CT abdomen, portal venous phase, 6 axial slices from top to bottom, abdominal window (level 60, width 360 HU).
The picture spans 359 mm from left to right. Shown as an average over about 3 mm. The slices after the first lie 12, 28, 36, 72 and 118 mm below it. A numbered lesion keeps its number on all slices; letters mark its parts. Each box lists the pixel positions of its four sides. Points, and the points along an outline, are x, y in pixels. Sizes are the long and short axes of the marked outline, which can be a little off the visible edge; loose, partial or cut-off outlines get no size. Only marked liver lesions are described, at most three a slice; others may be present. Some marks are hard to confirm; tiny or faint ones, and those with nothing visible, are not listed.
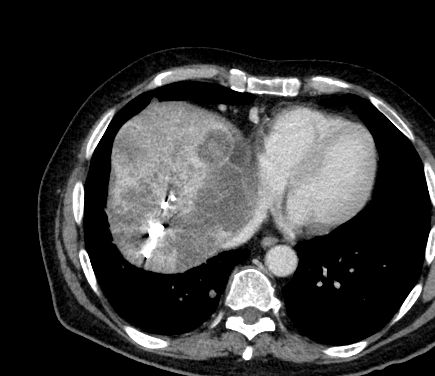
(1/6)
One marked liver lesion appears as two separate parts on this slice. (1a) Large heterogeneous part, in the liver, subcapsular, at (164, 221). (1b) Hypoattenuating part mainly in the right lobe, subcapsular, at (130, 150). Part 1a is heterogeneous, ranging from about 20 to 165 HU. A markedly hyperattenuating focus of over 1000 HU lies within it at (156, 230).
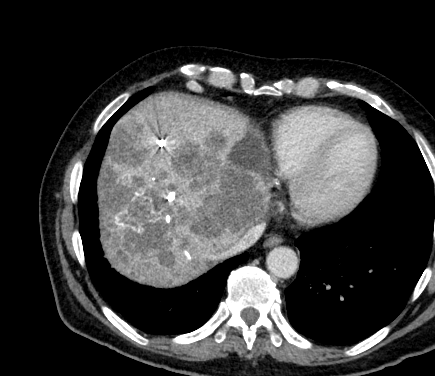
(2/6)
(1) This slice shows a large lobulated hypoattenuating lesion in the liver, subcapsular. Its attenuation is about 70 HU; the adjacent liver is about 115 HU. Its attenuation is heterogeneous, from about 40 to 125 HU. Position: (158, 233).
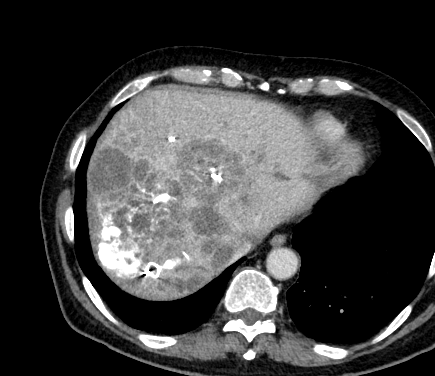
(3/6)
(1) Large heterogeneous lesion in the liver. A markedly hyperattenuating focus of over 300 HU lies within it at (108, 258). Position: (158, 235).
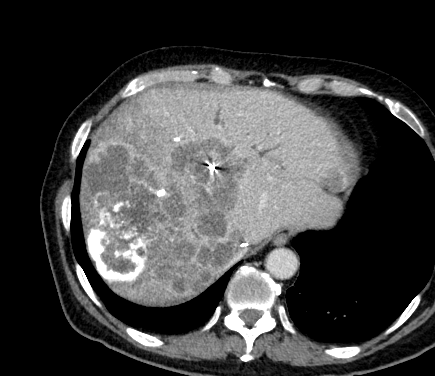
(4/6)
Two marked liver lesions are seen on this slice. (1) 153 by 140 mm heterogeneous lesion in the liver, subcapsular, within left=83, top=138, right=243, bottom=301. (2) Rounded hypoattenuating lesion, 20 by 17 mm, in the left liver lobe, within left=321, top=170, right=342, bottom=192. Lesion 1 is heterogeneous, ranging from about 40 to 225 HU. A markedly hyperattenuating focus of over 500 HU lies within it at (95, 248).
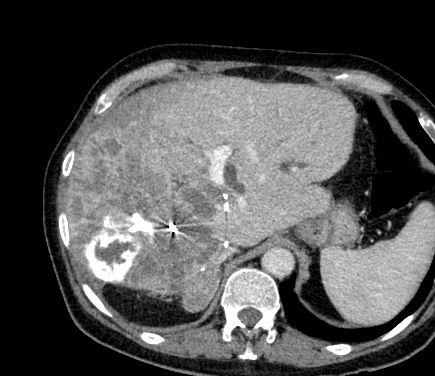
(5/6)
This slice shows at least two marked areas that join into one lesion outside it. (1a) Large heterogeneous part, mainly in the right lobe, at (151, 244). (1b) Hypoattenuating part, in the right hepatic lobe, at (95, 147). Part 1a could be a cluster of lesions or two adjacent lesions that have merged. A markedly hyperattenuating focus of over 300 HU lies within it at (119, 270).
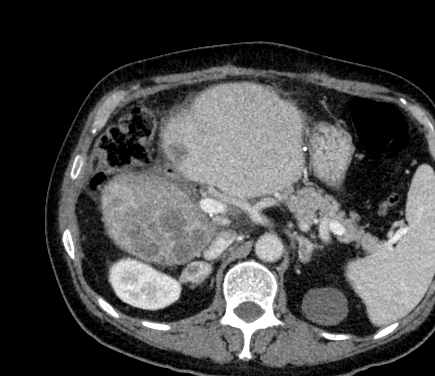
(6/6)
There are at least three marked areas on this slice; they are parts of at least two liver lesions. (1a) Large hypoattenuating part mainly in the right lobe, at (169, 238). This slice passes near its lower end. (3) 18 by 16 mm rounded hypoattenuating lesion in the liver, within left=167, top=143, right=187, bottom=162. (1b) Hypoattenuating part, in the right lobe, at (112, 200). It is larger on the slices above. Part 1a is hypoattenuating to the liver parenchyma by about 30 HU (65 versus 95 HU). It enhances unevenly, from about 40 to 105 HU.
Impression: Three marked liver lesions are seen on these slices in both lobes.